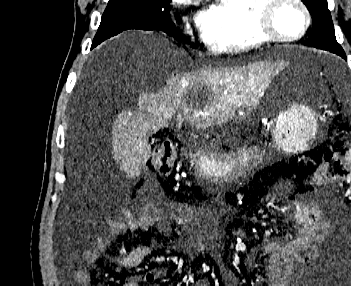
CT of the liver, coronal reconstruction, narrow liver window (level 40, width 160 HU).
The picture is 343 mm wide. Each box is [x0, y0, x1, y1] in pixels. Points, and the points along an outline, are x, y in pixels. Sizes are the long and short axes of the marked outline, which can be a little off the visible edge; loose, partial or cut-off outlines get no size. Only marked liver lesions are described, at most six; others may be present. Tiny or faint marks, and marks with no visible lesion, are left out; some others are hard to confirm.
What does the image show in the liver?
A rounded hypoattenuating mass lesion is seen in the left lobe; it measures about 3.1 x 2.9 cm on this plane.
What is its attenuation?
It is hypoattenuating to the liver parenchyma by about 35 HU (25 versus 60 HU).
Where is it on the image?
Position: [183, 80, 212, 110].